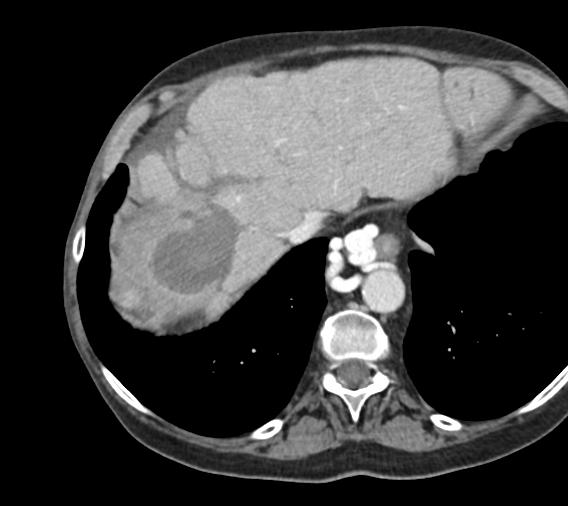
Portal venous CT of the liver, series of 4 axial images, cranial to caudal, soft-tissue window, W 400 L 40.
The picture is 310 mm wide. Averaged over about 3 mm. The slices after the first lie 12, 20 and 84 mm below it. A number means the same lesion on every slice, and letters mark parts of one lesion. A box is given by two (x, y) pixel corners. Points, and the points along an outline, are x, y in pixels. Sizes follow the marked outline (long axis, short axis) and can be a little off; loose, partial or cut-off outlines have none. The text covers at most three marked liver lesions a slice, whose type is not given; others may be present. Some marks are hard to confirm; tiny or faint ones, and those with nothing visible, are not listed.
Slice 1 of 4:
(1) This slice shows an ovoid poorly enhancing, hypoattenuating lesion in the right lobe, about 5.4 x 3.7 cm. It measures about 45 HU against about 105 HU in the liver around it. It is well circumscribed. Position: (150, 208)-(238, 293).
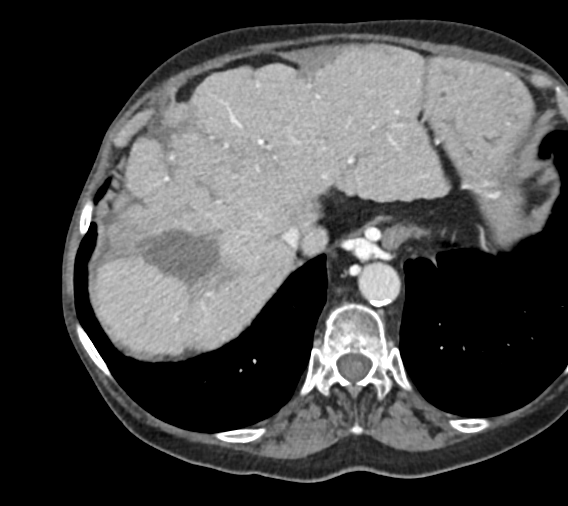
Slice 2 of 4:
(1) This slice shows a hypoattenuating lesion in the right liver lobe, about 4.5 x 3.0 cm. It measures about 35 HU against about 115 HU in the liver around it. It is well defined. Its bounding box is (143, 230)-(221, 285).
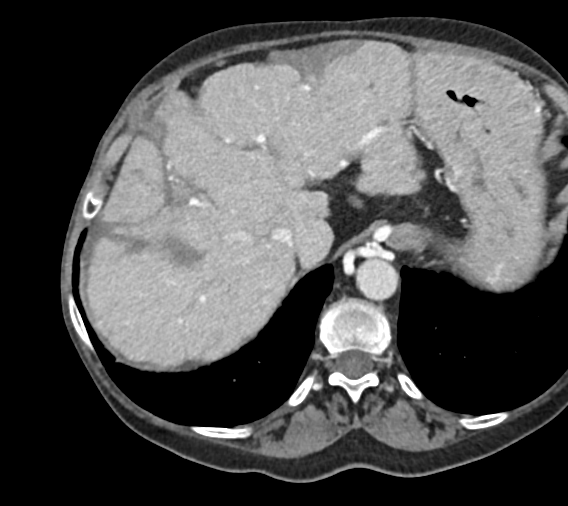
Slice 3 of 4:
(1) An ovoid poorly enhancing, hypoattenuating lesion is seen in the right lobe. This slice passes near its lower end. It is hypoattenuating to the liver parenchyma by about 70 HU (50 versus 120 HU). It lies at (181, 253).
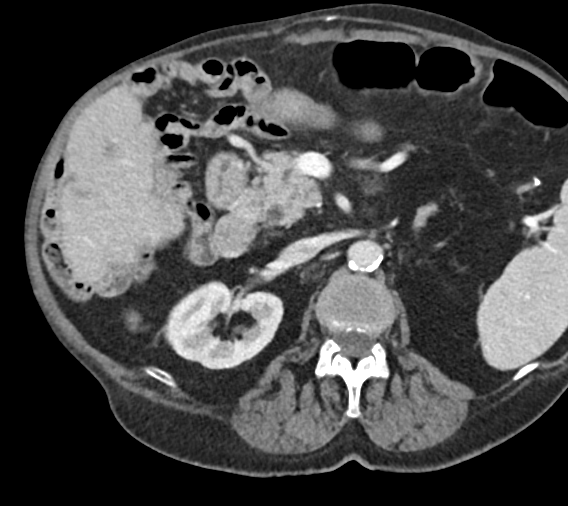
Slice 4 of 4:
(2) Hypoattenuating focal lesion in the right hepatic lobe. Location on the image: (109, 149).
IMPRESSION: These slices show two marked liver lesions in the right lobe. The largest is 5.2 x 4.8 x 3.7 cm in extent (transverse x anteroposterior x craniocaudal), about 36 mL.